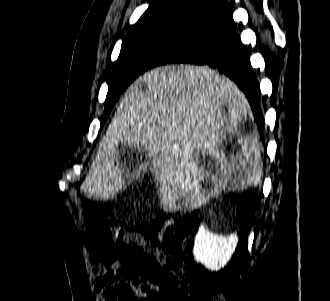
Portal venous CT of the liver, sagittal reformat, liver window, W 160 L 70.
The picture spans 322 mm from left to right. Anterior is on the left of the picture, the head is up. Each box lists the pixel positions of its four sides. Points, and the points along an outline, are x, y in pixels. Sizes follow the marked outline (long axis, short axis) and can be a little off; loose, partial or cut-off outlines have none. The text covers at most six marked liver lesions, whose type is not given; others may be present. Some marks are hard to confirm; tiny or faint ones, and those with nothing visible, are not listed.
Description: There are at least five marked areas on this plane; they are parts of at least four liver lesions. (1a) Poorly enhancing, hypoattenuating part in the right liver lobe, 9.2 x 3.1 cm overall, outline (241, 113) (250, 113) (255, 123) (255, 132) (251, 136) (245, 136) (241, 141) (243, 159) (239, 165) (231, 165) (220, 155) (220, 173) (214, 182) (212, 192) (202, 194) (199, 185) (202, 176) (194, 154) (195, 152) (216, 154) (216, 145) (221, 133) (228, 131). (2) 4.2 x 4.0 cm round hypoattenuating, poorly enhancing mass in the right liver lobe, within left=113, top=141, right=152, bottom=181. (3) Poorly enhancing, hypoattenuating lesion, 2.1 x 1.5 cm, in the right lobe, within left=176, top=190, right=190, bottom=210. (1b) Hypoattenuating part, 1.4 x 0.9 cm, in the right liver lobe, toward the back, within left=222, top=104, right=231, bottom=116. (4) Hypoattenuating, poorly enhancing focal lesion, 1.0 x 1.0 cm, in the right lobe, within left=137, top=82, right=146, bottom=91. Part 1a is hypoattenuating to the liver parenchyma by about 40 HU (40 versus 80 HU). Its outline is notched, as when neighboring lesions touch.
Impression: Multiple liver lesions in the right lobe, up to 9.2 cm here. All are hypoattenuating to the liver.